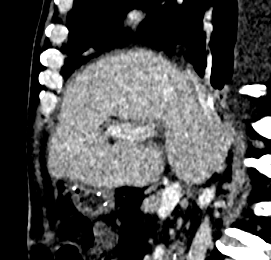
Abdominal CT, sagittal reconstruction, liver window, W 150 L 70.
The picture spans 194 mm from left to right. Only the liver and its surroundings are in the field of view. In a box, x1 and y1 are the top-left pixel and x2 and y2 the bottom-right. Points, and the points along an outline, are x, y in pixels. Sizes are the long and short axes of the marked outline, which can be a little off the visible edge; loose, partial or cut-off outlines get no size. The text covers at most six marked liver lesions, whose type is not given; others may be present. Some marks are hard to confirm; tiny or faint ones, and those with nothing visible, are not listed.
No marked lesion here.